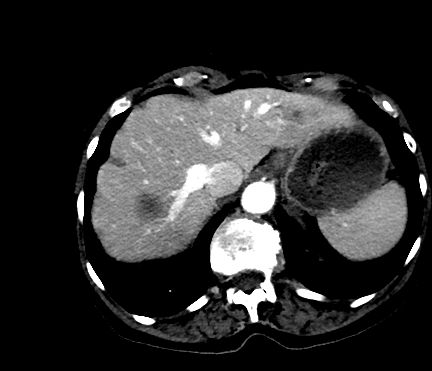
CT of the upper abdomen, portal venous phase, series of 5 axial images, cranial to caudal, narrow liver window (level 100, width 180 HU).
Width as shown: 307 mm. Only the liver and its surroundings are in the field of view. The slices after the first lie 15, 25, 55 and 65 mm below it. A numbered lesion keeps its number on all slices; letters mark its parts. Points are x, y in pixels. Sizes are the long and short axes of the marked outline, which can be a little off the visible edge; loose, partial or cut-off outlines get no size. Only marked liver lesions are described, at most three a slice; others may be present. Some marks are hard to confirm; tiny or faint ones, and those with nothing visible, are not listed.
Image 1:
Two marked liver lesions are seen on this slice. (1) 23 x 22 mm round hypoattenuating focal lesion in the right hepatic lobe, at (152, 207). (2) Hypoattenuating lesion in the left liver lobe, at (293, 115). This slice passes near its upper end. Lesion 1's attenuation is about 75 HU; the adjacent liver is about 110 HU.
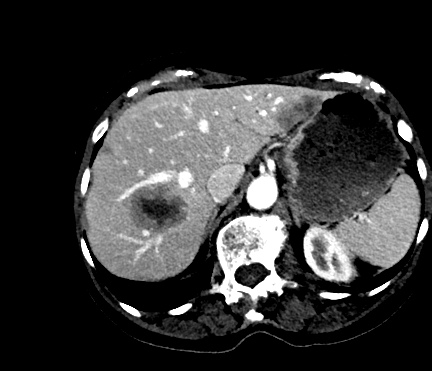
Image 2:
This slice shows two marked liver lesions. (1) 42 x 35 mm hypoattenuating mass in the right lobe, at (158, 207). (2) Hypoattenuating lesion, in the left hepatic lobe, at (290, 118). Lesion 1's attenuation is about 70 HU; the adjacent liver is about 115 HU. It is partially enhancing, ranging from about 25 to 95 HU.
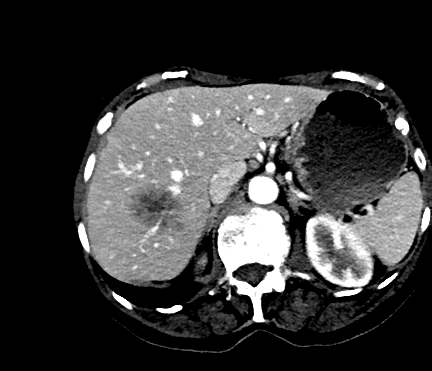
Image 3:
(1) A hypoattenuating mass is seen in the right lobe; it measures about 36 x 29 mm on this slice. It is hypoattenuating to the liver parenchyma by about 35 HU (80 versus 115 HU).
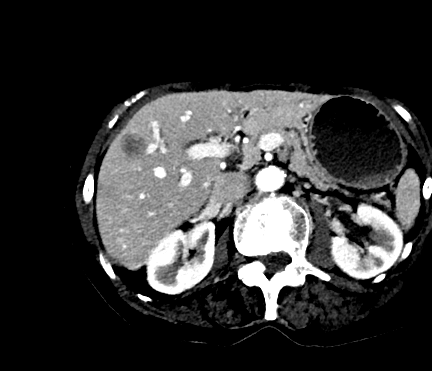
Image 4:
(3) There is a rounded hypoattenuating lesion in the right liver lobe, measuring about 20 x 17 mm. Its attenuation is about 85 HU; the adjacent liver is about 120 HU.
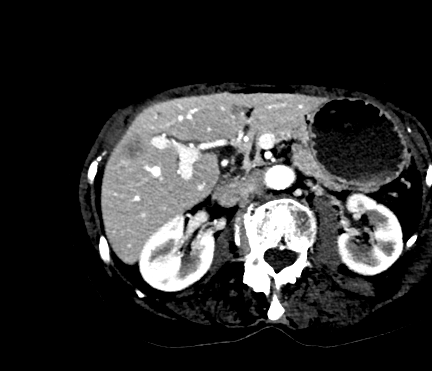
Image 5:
(3) Hypoattenuating focal lesion in the right hepatic lobe, about 17 x 14 mm. It is hypoattenuating to the liver parenchyma by about 30 HU (95 versus 125 HU).
Impression: Three liver lesions are marked in the scan in both lobes. The largest has a longest axial diameter of 42 mm over all slices, spans 35 mm from top to bottom and holds about 26 mL.